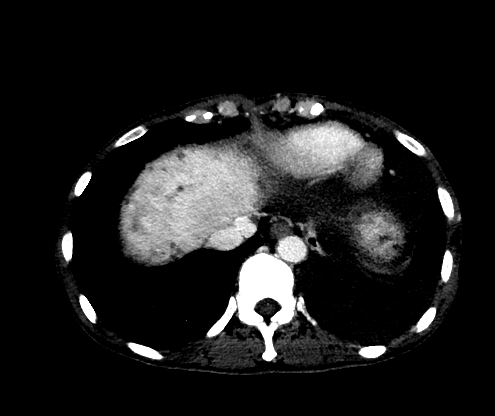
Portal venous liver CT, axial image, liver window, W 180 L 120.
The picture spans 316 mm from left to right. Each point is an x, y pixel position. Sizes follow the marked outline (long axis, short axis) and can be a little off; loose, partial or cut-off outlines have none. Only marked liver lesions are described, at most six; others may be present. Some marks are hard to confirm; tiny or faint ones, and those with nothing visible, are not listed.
Description: Two marked liver lesions are seen on this slice. (1) 5 mm hypoattenuating lesion in the liver, at (180, 188). (2) Hypoattenuating lesion, 4 mm, in the liver, at (179, 153). At this size, both are too small to characterize.
Impression: Multiple liver lesions, up to 5 mm here.